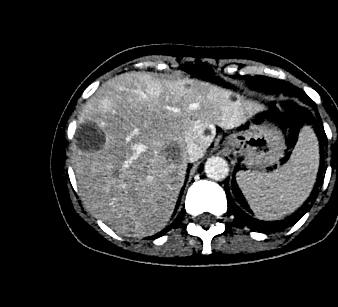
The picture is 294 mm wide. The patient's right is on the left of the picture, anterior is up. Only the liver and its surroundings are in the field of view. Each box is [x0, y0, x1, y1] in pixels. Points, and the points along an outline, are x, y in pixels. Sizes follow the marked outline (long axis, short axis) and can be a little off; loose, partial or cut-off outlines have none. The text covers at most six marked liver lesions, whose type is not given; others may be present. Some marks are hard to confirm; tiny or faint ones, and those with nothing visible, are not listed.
Portal venous liver CT, axial slice, liver window, W 200 L 80.
This slice shows at least five marked liver lesions. (1) Hypoattenuating lesion, 29 by 26 mm, in the right lobe, outline 86,121 94,122 102,130 105,141 100,149 93,151 84,151 78,148 75,144 74,134 76,127 79,124. (2) Lobulated hypoattenuating lesion in the liver, at (173, 153). (3) Hypoattenuating lesion, 9 mm, in the right hepatic lobe, outline 116,167 119,167 120,169 120,174 116,177 112,173 113,169. (4) Hypoattenuating lesion, 7 mm, in the liver, outline 207,128 210,129 211,131 211,133 208,135 204,134 204,131. (5) 6 mm hypoattenuating lesion in the left lobe, within [230, 96, 236, 100]. Lesions 4 and 5 are too small to characterize. Lesion 1's attenuation is about 30 HU; the adjacent liver is about 85 HU. Its margin is well defined.